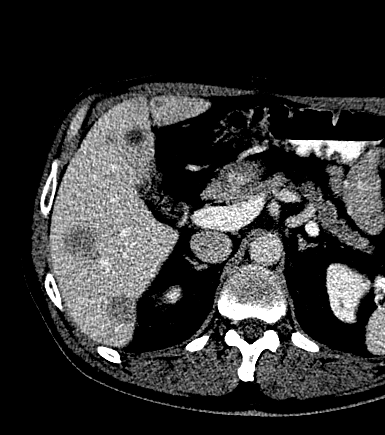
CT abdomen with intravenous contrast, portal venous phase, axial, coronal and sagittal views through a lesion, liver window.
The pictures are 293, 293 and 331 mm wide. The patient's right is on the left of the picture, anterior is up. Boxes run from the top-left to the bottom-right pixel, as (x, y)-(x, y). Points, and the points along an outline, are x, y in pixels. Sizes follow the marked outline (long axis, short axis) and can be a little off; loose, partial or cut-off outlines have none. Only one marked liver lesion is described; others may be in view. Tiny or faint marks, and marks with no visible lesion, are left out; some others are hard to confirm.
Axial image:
Hypoattenuating lesion in the right lobe, toward the back, about 2.3 x 2.0 cm. Its attenuation is about 80 HU; the adjacent liver is about 110 HU. Position: (106, 295)-(134, 322).
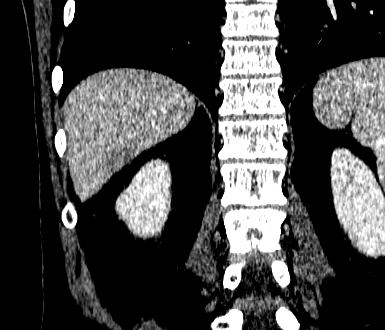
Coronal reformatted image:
2.4 x 1.6 cm. Location on the image: (106, 145)-(135, 168).
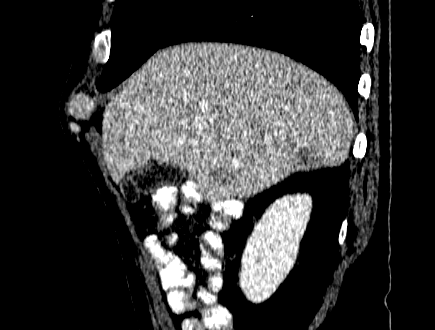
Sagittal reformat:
It lies at (307, 157).
Conclusion: Hypoattenuating lesion in the right lobe.